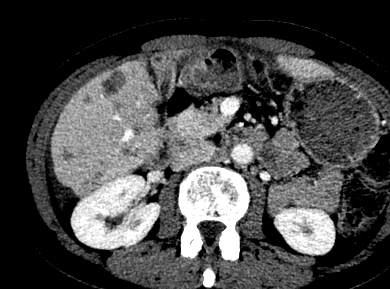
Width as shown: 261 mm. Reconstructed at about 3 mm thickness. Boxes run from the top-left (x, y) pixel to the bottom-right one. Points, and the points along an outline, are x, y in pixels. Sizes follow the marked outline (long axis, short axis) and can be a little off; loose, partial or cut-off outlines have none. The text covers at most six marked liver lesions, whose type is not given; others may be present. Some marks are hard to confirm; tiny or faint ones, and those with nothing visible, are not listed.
CT abdomen, portal venous phase, transverse slice, narrow liver window (level 100, width 200 HU).
{"findings": "At least three marked liver lesions are seen on this slice. (1) Oval hypoattenuating focal lesion, 1.9 x 1.3 cm, in the right lobe, anteriorly, outline 114,71 120,71 123,74 125,81 115,94 107,96 103,91 102,82. (2) 0.6 cm hypoattenuating lesion in the right liver lobe, outline 64,152 70,153 71,156 69,158 64,158. (3) 0.4 cm hypoattenuating focal lesion in the right hepatic lobe, anteriorly, within (84, 97) to (90, 102). Lesions 2 and 3 are too small to characterize.", "appearance": "Lesion 1's attenuation is about 65 HU; the adjacent liver is about 120 HU. Its margin is well defined.", "impression": "Multiple liver lesions in the right lobe, up to 1.9 cm here. All are hypoattenuating to the liver."}